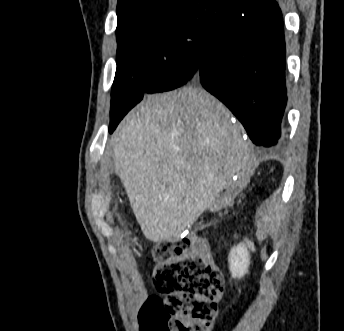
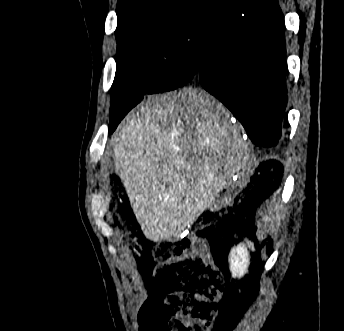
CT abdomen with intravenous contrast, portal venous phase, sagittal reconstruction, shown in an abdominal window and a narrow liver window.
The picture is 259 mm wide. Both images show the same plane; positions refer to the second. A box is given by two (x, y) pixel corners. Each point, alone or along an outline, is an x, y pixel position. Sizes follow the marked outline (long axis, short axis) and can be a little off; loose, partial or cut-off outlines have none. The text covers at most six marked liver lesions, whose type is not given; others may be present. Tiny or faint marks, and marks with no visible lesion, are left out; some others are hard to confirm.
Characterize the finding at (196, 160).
Mildly hypoattenuating mass in the right lobe. Its attenuation is about 70 HU; the adjacent liver is about 85 HU.
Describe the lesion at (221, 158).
Faintly hypoattenuating lesion in the right liver lobe, toward the back. It is hypoattenuating to the liver parenchyma by about 15 HU (65 versus 80 HU).